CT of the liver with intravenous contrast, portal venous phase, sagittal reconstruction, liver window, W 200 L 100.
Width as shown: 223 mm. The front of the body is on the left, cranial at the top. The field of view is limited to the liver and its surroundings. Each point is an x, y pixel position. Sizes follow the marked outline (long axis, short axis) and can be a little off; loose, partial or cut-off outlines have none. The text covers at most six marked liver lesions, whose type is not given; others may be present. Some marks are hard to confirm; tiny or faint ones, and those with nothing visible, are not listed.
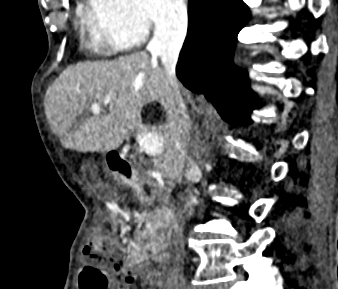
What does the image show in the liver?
Round hypoattenuating lesion in the liver, about 18 by 17 mm.
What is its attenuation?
It measures about 30 HU against about 120 HU in the liver around it. It is well circumscribed.